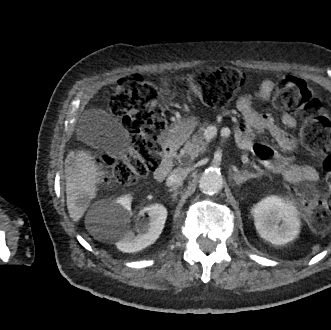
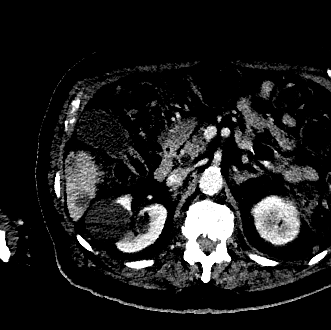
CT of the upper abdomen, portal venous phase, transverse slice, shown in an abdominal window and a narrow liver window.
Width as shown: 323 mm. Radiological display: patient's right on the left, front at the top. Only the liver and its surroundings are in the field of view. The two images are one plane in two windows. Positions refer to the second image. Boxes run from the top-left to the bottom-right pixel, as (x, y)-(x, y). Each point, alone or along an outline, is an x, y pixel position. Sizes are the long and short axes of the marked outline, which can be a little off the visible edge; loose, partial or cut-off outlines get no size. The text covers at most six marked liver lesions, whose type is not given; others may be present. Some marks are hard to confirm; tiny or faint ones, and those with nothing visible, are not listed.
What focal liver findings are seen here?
This slice shows a hypoattenuating lesion in the right lobe, about 1.7 x 1.3 cm.
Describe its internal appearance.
It measures about 30 HU against about 80 HU in the liver around it.
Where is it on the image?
Outline: (83, 193) (87, 193) (90, 196) (90, 199) (85, 206) (78, 206) (76, 205) (75, 200) (78, 195).